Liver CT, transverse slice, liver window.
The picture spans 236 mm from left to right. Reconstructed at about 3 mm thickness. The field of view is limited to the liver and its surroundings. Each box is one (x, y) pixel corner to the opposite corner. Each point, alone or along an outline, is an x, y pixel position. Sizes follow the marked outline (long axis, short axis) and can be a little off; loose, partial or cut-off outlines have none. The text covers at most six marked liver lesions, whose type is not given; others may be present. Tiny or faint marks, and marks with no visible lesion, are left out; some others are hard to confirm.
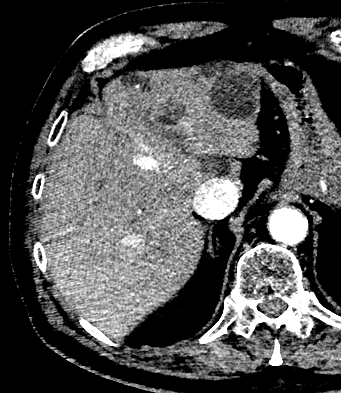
There are four marked areas on this slice; they are parts of three liver lesions. (1a) 5.1 x 3.4 cm hypoattenuating part mainly in the left lobe, subcapsular, outline 206,62 227,62 229,67 238,71 245,71 253,78 257,87 257,106 251,115 242,118 231,117 220,113 214,108 211,100 211,92 217,74 206,74 201,70 200,63. (2) 2.3 x 1.6 cm oval hypoattenuating lesion in the liver, outline 212,155 225,155 230,157 233,160 231,170 227,174 220,176 214,176 205,173 202,170 202,160. (1b) Oval hypoattenuating part, 2.1 x 1.4 cm, in the liver, outline 169,104 178,104 182,106 183,113 176,124 163,126 158,123 157,118 164,108. (3) Hypoattenuating lesion, 2.1 x 1.0 cm, in the liver, subcapsular, outline 130,73 134,73 140,77 148,79 150,84 149,90 143,91 137,85 124,85 121,79. Part 1a measures about 5 HU against about 40 HU in the liver around it.